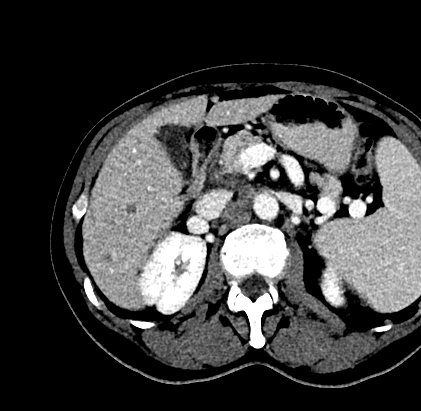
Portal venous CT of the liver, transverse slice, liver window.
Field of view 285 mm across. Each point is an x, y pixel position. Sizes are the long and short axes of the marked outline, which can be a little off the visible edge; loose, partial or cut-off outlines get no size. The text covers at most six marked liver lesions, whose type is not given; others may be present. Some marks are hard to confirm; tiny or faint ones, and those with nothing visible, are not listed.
Two marked liver lesions are seen on this slice. (1) Hypoattenuating lesion in the right lobe, at (131, 209). This slice passes near its upper end. (2) 4 mm hypoattenuating lesion in the right liver lobe, posteriorly, at (107, 257). At this size, lesion 2 is too small to characterize.